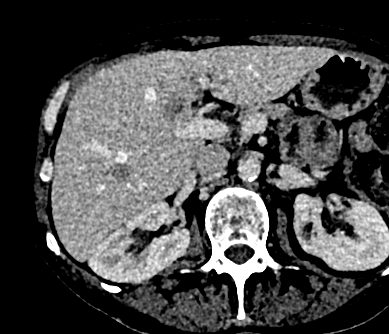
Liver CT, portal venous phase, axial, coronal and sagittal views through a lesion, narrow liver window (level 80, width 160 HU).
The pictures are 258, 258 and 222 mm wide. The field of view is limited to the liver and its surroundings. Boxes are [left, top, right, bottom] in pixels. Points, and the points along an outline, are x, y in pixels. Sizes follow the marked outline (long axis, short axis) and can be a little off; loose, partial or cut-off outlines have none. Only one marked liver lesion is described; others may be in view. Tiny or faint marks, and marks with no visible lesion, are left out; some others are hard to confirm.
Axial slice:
Rounded hypoattenuating lesion in the right lobe, about 13 x 11 mm. It is hypoattenuating to the liver parenchyma by about 30 HU (70 versus 100 HU). Its outline runs through 120,164 128,166 130,170 129,176 125,180 117,179 111,172 116,165.
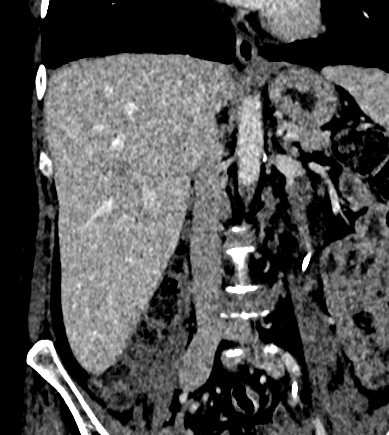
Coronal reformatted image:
13 x 10 mm. Its outline runs through 117,161 124,161 128,164 130,169 127,174 114,174 111,167.
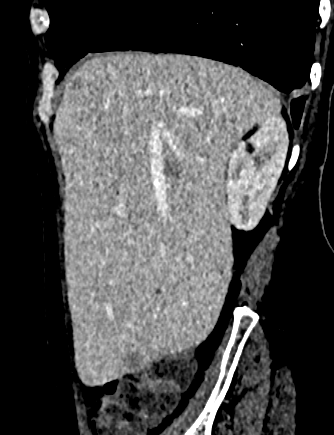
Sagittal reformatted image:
13 x 12 mm. Its outline runs through 166,161 175,161 179,164 180,171 176,177 174,175 165,174 164,169.
Conclusion: The lesion has a longest axial diameter of 13 mm over all slices, spans 11 mm from top to bottom and holds about 0.81 mL.